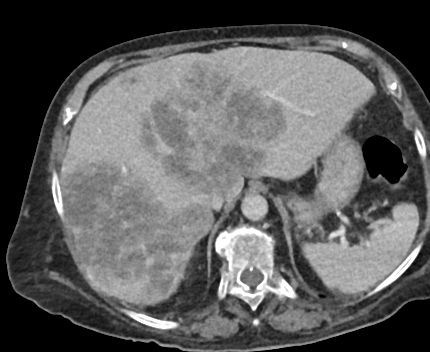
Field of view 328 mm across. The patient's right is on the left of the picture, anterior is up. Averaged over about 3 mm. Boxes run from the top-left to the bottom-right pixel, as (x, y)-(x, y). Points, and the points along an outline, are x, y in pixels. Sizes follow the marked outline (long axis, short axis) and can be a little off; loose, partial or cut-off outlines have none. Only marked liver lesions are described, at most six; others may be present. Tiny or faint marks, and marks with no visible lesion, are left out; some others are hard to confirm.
Abdominal CT with intravenous contrast, portal venous phase, transverse slice, abdominal window (level 50, width 400 HU).
Findings: There are three marked areas on this slice; they are parts of two liver lesions. (1a) Hypoattenuating part, 111 by 102 mm, in the liver, outline (195, 62) (211, 68) (222, 68) (236, 84) (255, 91) (267, 104) (278, 104) (284, 118) (284, 127) (274, 138) (263, 143) (265, 156) (259, 170) (243, 175) (224, 195) (202, 192) (177, 180) (166, 172) (160, 159) (141, 141) (142, 120) (151, 104) (178, 89) (188, 68). (1b) Hypoattenuating part in the right lobe, 120 by 92 mm overall, outline (102, 162) (116, 166) (129, 178) (143, 183) (168, 217) (193, 206) (204, 207) (210, 213) (209, 227) (190, 248) (176, 283) (167, 295) (152, 293) (144, 277) (113, 279) (105, 284) (95, 282) (77, 261) (78, 231) (66, 218) (62, 182) (66, 175) (78, 167). (2) 13 by 11 mm hypoattenuating focal lesion in the right hepatic lobe, anteriorly, outline (129, 72) (133, 73) (137, 77) (136, 83) (132, 85) (126, 85) (121, 81) (122, 76). Part 1a is hypoattenuating to the liver parenchyma by about 45 HU (70 versus 115 HU). It enhances unevenly, from about 40 to 105 HU.
IMPRESSION: Multiple liver lesions in both lobes, up to 12.0 cm here. All are hypoattenuating to the liver.